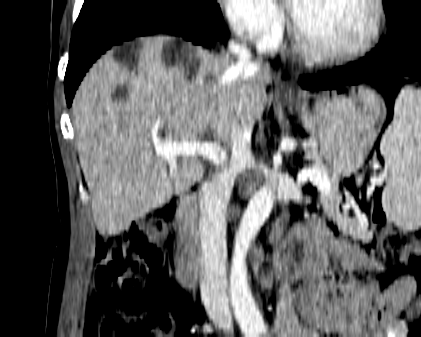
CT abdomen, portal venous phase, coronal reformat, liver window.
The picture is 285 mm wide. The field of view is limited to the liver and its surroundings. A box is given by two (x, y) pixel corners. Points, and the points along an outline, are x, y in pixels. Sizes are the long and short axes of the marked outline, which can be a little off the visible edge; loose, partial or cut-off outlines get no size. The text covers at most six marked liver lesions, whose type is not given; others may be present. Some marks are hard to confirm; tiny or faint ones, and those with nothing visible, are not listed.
On this image: This plane shows three marked areas, which belong to two liver lesions. (1) Lobulated hypoattenuating, poorly enhancing mass lesion in the liver, subcapsular, 32 by 21 mm overall, outline (166, 40) (183, 40) (184, 44) (189, 44) (189, 48) (193, 49) (194, 57) (198, 58) (199, 62) (197, 74) (194, 75) (194, 79) (187, 79) (185, 71) (180, 70) (179, 66) (165, 66) (165, 62) (162, 61) (162, 49) (163, 44) (166, 43). (2a) 22 by 18 mm poorly enhancing, hypoattenuating part in the right hepatic lobe, abutting the liver capsule, outline (122, 40) (136, 40) (136, 43) (138, 44) (138, 61) (135, 70) (127, 70) (126, 66) (120, 66) (120, 62) (115, 61) (115, 58) (113, 57) (113, 49) (116, 48) (116, 44) (121, 44). (2b) 12 by 10 mm poorly enhancing, hypoattenuating part in the right liver lobe, outline (119, 84) (124, 84) (124, 88) (126, 89) (126, 97) (122, 97) (121, 101) (118, 101) (117, 97) (112, 97) (114, 89) (118, 89). Lesion 1 is hypoattenuating to the liver parenchyma by about 60 HU (50 versus 110 HU). It could be a cluster of lesions or two adjacent lesions that have merged.
Conclusion: Multiple liver lesions, up to 3.2 cm here. All are hypoattenuating to the liver.